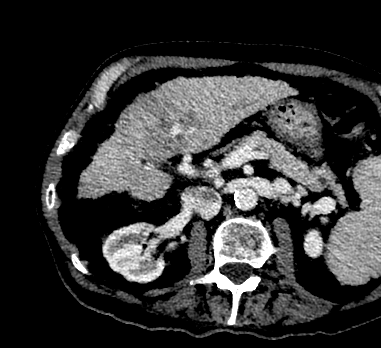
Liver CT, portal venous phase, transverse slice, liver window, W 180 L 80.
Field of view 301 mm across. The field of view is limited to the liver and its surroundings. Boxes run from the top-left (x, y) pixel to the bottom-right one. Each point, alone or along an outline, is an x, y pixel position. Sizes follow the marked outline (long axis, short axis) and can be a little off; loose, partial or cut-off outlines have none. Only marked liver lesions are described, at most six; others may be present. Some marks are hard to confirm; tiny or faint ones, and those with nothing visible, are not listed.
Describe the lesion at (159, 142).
Slightly hypoattenuating lesion in the liver. It measures about 85 HU against about 95 HU in the liver around it.
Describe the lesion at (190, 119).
Hypoattenuating lesion in the liver. Its attenuation is about 75 HU; the adjacent liver is about 100 HU.